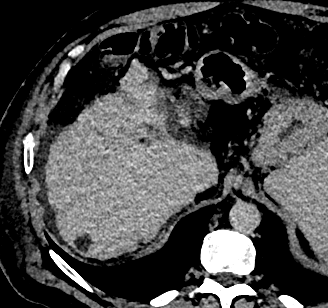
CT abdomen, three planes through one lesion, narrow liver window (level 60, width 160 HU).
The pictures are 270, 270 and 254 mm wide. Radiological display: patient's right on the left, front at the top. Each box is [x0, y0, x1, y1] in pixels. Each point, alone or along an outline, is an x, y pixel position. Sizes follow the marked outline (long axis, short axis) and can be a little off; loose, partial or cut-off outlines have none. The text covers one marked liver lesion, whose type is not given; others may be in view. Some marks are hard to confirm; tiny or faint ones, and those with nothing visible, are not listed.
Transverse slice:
Round hypoattenuating lesion in the right liver lobe, posteriorly, about 1.5 x 1.4 cm. It measures about 5 HU against about 75 HU in the liver around it. It is well circumscribed. Its outline runs through 86,234 91,239 91,245 86,251 81,251 76,248 74,241 78,236.
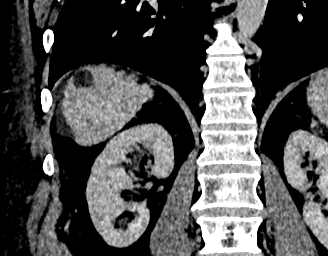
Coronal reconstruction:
1.8 x 1.6 cm. Its edge follows 79,70 88,70 92,76 92,83 87,88 79,88 73,83 73,74 78,72.
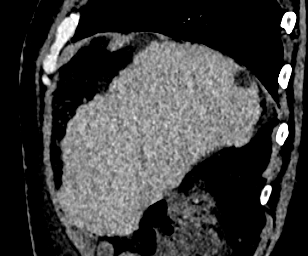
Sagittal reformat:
1.7 x 1.6 cm. Outline: 238,70 246,70 252,75 253,79 248,88 241,88 240,86 237,86 235,84 234,75.
Summary: The lesion has a longest axial diameter of 17 mm over all slices, spans 15 mm from top to bottom and holds about 2.3 mL.